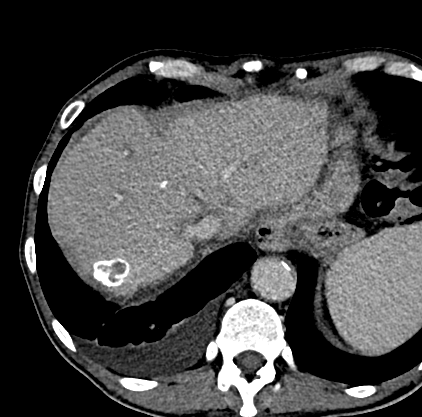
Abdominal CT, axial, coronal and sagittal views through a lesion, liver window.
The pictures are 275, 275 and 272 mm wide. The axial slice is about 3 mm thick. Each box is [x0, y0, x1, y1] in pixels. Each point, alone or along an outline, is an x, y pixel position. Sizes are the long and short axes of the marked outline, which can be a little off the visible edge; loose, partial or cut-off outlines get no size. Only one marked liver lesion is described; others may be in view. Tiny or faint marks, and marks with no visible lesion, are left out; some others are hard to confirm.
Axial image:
This slice shows a hyperattenuating lesion in the right liver lobe, toward the back, about 22 x 17 mm. Its attenuation is about 115 HU; the adjacent liver is about 80 HU. Its edge follows 106,260 119,261 125,266 122,280 109,286 99,283 93,275 93,270 96,264 100,261.
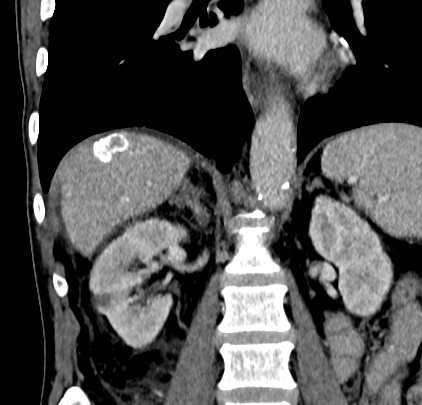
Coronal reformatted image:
22 x 16 mm. Its outline runs through 108,133 116,133 117,135 122,136 124,146 118,154 112,155 108,160 101,160 97,157 93,144 95,139 99,136 107,135.
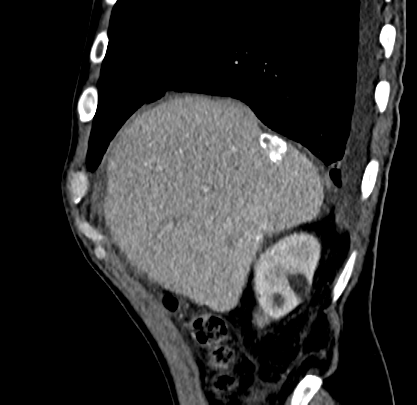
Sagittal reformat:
19 x 17 mm. Its edge follows 269,133 281,136 286,144 284,154 277,160 270,158 263,151 260,145 261,138.
IMPRESSION: The lesion has a longest axial diameter of 22 mm over all slices, spans 18 mm from top to bottom and holds about 3.3 mL.